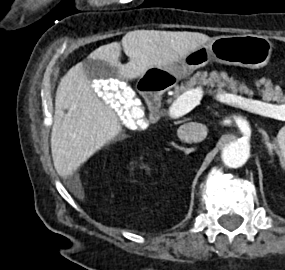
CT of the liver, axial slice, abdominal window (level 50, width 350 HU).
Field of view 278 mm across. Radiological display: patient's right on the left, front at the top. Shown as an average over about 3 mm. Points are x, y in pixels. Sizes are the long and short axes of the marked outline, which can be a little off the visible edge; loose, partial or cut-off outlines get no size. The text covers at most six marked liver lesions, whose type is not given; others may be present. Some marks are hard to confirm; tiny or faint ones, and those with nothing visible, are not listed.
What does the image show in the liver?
A hypoattenuating focal lesion is seen in the right lobe; it measures about 0.5 cm on this slice. At this size it is too small to characterize.
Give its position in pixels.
Location on the image: (65, 111).